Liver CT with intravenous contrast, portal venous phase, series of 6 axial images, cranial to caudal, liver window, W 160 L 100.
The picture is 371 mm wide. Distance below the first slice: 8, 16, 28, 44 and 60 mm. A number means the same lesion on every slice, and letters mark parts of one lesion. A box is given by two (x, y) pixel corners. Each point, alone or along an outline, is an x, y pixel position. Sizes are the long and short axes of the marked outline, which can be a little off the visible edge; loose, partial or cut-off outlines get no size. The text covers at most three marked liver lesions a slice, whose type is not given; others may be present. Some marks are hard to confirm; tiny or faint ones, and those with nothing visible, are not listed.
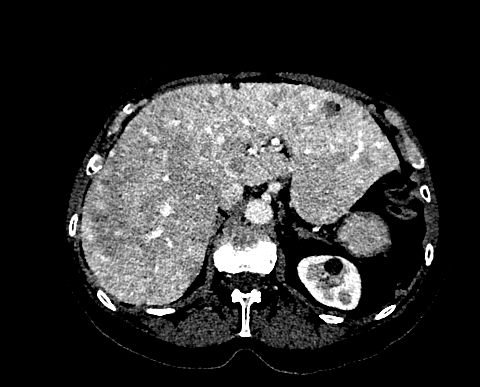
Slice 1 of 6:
At least four marked liver lesions are seen on this slice. (1) Faintly hypoattenuating lesion, in the right lobe, at (102, 238). (2) 1.5 x 1.3 cm round hypoattenuating lesion in the left hepatic lobe, within (322, 101)-(340, 117). (3) 1.3 x 1.2 cm rounded hypoattenuating lesion in the liver, within (229, 158)-(245, 172). Lesion 1 is hypoattenuating to the liver parenchyma by about 15 HU (100 versus 115 HU).
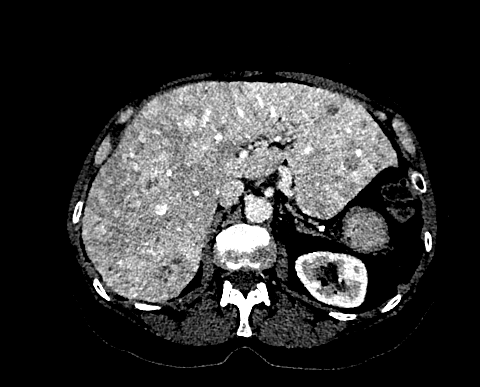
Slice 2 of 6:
This slice shows at least five marked liver lesions. (4) Hypoattenuating lesion in the right liver lobe, toward the back, at (177, 269). (5) Hypoattenuating lesion in the left liver lobe, at (350, 161). (2) 1.1 x 0.9 cm oval hypoattenuating lesion in the left lobe, within (324, 104)-(338, 114). Lesion 4 measures about 105 HU against about 125 HU in the liver around it. It enhances unevenly, from about 65 to 130 HU.
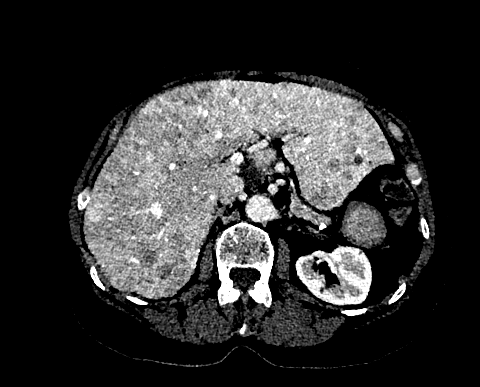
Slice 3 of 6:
There are five marked areas on this slice; they are parts of four liver lesions. (4) Hypoattenuating mass lesion, in the right lobe, toward the back, at (175, 269). (5a) Hypoattenuating part, in the left lobe, at (351, 147). (1) Mildly hypoattenuating lesion, in the right hepatic lobe, at (108, 233). Lesion 4's attenuation is about 100 HU; the adjacent liver is about 120 HU. Its outline is notched, as when neighboring lesions touch.
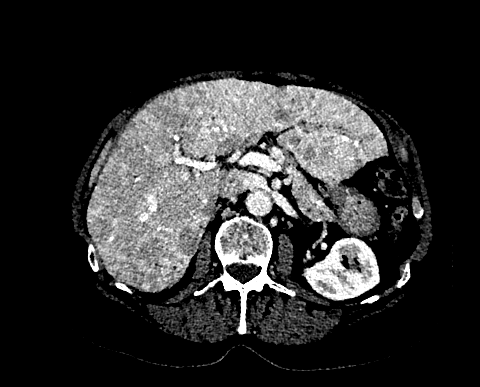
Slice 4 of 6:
This slice shows at least four marked areas, which belong to at least three liver lesions. (4a) Hypoattenuating part, 2.1 x 1.7 cm, mostly in the right hepatic lobe, within (178, 227)-(199, 254). (4b) Slightly hypoattenuating part in the right hepatic lobe, toward the back, at (150, 253). (6) 1.3 x 0.9 cm ovoid hypoattenuating lesion in the left liver lobe, within (275, 109)-(290, 121). Part 4a is hypoattenuating to the liver parenchyma by about 30 HU (95 versus 125 HU).
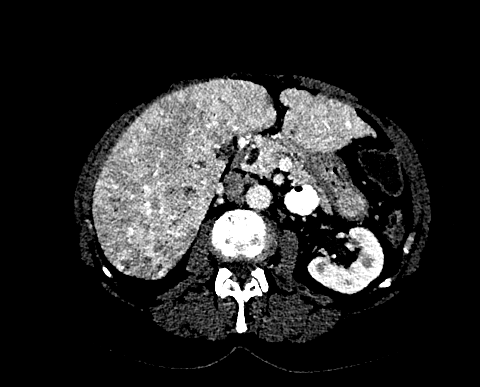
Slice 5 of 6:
At least five marked liver lesions are seen on this slice. (4) Large mildly hypoattenuating mass lesion, in the right hepatic lobe, at (146, 259). (7) Faintly hypoattenuating lesion, in the liver, at (176, 135). (8) Faintly hypoattenuating lesion mainly in the right lobe, at (174, 206). Lesion 4 is hypoattenuating to the liver parenchyma by about 15 HU (110 versus 125 HU). It shows heterogeneous contrast enhancement, from about 75 to 145 HU.
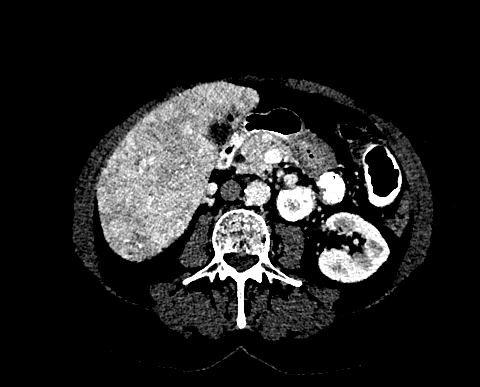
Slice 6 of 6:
At least two marked liver lesions are seen on this slice. (7) Mildly hypoattenuating lesion in the liver, at (174, 137). (4) Hypoattenuating focal lesion in the right liver lobe, at (140, 239). It is larger on the slices above. Lesion 7 measures about 115 HU against about 125 HU in the liver around it.
IMPRESSION: The scan holds more than 15 marked liver lesions in both lobes.